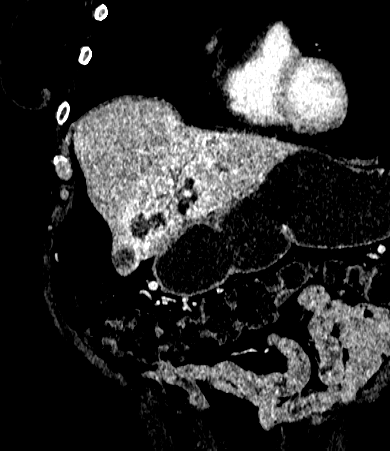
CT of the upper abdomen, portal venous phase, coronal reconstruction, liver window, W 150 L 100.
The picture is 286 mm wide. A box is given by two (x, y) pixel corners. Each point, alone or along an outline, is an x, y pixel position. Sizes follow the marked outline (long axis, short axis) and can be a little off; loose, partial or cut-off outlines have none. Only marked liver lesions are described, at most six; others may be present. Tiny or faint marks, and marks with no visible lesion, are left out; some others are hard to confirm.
{"findings": "Two marked liver lesions are seen on this plane. (1) Hypoattenuating lesion, 27 by 18 mm, mainly in the right lobe, within (130, 213)-(165, 238). (2) 17 by 16 mm round hypoattenuating, poorly enhancing lesion in the right lobe, subcapsular, within (113, 246)-(134, 267).", "appearance": "Lesion 1 is hypoattenuating to the liver parenchyma by about 75 HU (60 versus 135 HU). It is partially enhancing, ranging from about 30 to 95 HU. Its margin is well defined.", "impression": "Two liver lesions in the right lobe, the largest 2.7 cm on this plane."}